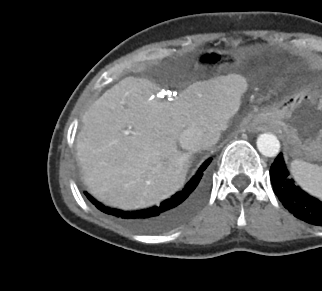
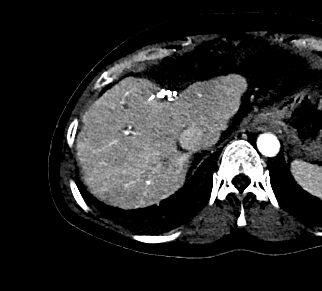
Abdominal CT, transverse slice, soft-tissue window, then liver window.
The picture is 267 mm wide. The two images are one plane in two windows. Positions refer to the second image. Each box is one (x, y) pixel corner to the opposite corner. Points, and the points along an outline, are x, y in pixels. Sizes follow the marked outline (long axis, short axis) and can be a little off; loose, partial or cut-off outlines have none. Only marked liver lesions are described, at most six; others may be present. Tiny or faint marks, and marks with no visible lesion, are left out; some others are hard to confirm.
Findings: A hypoattenuating lesion is seen in the right lobe. It is larger on the slices below. It lies at (165, 161).
Impression: Hypoattenuating lesion in the right lobe on this slice.